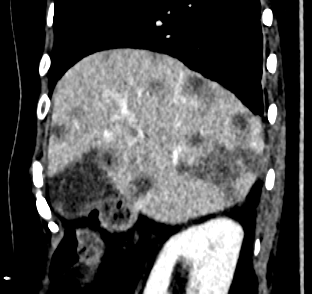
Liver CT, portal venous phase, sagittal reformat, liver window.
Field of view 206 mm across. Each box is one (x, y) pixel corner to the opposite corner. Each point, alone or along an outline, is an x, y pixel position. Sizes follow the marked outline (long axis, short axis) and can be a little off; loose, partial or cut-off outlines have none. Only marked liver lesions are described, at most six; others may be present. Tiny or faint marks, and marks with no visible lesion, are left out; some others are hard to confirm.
{"findings": "There are at least seven marked areas on this plane; they are parts of at least five liver lesions. (1a) Large hypoattenuating part in the right lobe, at (219, 166). (1b) Hypoattenuating part, in the right lobe, subcapsular, at (197, 88). (2a) Hypoattenuating, poorly enhancing part, 20 x 15 mm, in the right liver lobe, within (128, 171) to (153, 199). (2b) Hypoattenuating, poorly enhancing part in the right liver lobe, anteriorly, at (110, 158). (3) 13 x 11 mm hypoattenuating, poorly enhancing focal lesion in the liver, within (49, 123) to (68, 138). (4) Hypoattenuating lesion, in the right liver lobe, at (157, 85). Only its margin lies in this plane.", "appearance": "Part 1a's attenuation is about 55 HU; the adjacent liver is about 95 HU. It enhances only in part, measuring from about 35 to 95 HU. It could be a cluster of lesions or two adjacent lesions that have merged.", "impression": "Multiple liver lesions. All are hypoattenuating to the liver."}